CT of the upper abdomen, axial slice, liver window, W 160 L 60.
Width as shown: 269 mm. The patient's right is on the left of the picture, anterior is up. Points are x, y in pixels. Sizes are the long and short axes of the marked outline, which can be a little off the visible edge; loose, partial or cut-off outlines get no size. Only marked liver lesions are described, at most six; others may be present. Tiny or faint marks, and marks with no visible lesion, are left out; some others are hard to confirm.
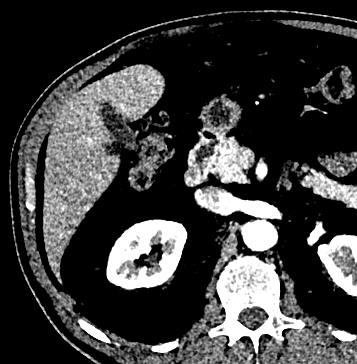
There is a hypoattenuating lesion in the right liver lobe, subcapsular, measuring about 1.2 x 1.0 cm. It measures about 0 HU against about 75 HU in the liver around it. It is well defined. Location on the image: (111, 148).